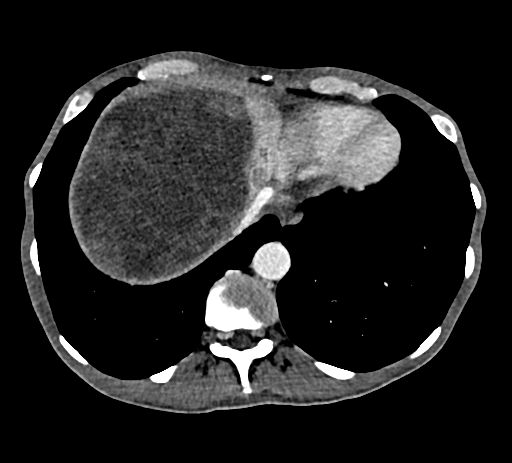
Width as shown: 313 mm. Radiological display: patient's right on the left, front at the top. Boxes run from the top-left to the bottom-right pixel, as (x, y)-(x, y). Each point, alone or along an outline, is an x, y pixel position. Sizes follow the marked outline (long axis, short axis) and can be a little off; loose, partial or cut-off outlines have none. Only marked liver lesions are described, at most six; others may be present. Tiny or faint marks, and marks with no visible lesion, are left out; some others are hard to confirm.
Abdominal CT, portal venous phase, axial image, liver window.
- Findings: This slice shows an ovoid hypoattenuating, poorly enhancing lesion in the liver, subcapsular, about 137 by 103 mm.
- Appearance: It measures about 35 HU against about 120 HU in the liver around it.
- Position: (77, 79)-(256, 282).
- Impression: Ovoid hypoattenuating, poorly enhancing lesion in the liver, up to 13.7 cm here.